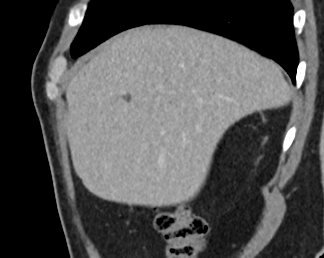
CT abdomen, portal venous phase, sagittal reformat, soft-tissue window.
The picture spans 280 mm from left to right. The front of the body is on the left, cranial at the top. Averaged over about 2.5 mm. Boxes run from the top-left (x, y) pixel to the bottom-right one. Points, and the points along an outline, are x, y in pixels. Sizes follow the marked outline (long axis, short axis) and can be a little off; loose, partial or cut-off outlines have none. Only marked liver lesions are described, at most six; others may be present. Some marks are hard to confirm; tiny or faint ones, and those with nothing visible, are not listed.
FINDINGS: Hypoattenuating lesion in the right lobe, about 0.8 cm. It is too small to characterize. Outline: 125,94 129,94 131,96 129,102 124,100 123,95.
Conclusion: Hypoattenuating lesion, 8 mm, in the right lobe.